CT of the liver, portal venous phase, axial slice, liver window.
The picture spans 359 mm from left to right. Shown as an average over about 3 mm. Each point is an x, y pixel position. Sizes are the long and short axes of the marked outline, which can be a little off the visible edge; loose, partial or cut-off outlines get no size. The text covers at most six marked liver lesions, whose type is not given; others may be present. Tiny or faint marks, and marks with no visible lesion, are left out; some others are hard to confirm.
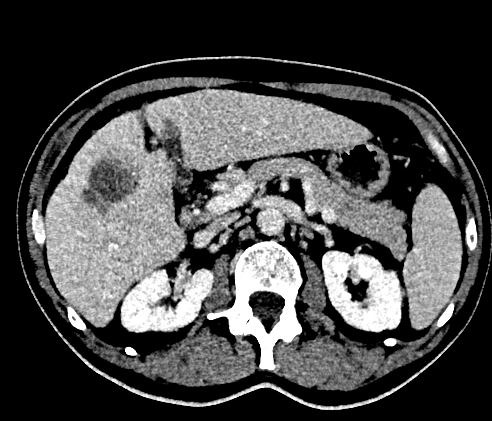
- Findings: A poorly enhancing, hypoattenuating mass lesion is seen in the right hepatic lobe. It is larger on the slices above.
- Appearance: It is hypoattenuating to the liver parenchyma by about 50 HU (45 versus 95 HU).
- Position: (109, 181).
- Impression: Poorly enhancing, hypoattenuating mass lesion in the right hepatic lobe.